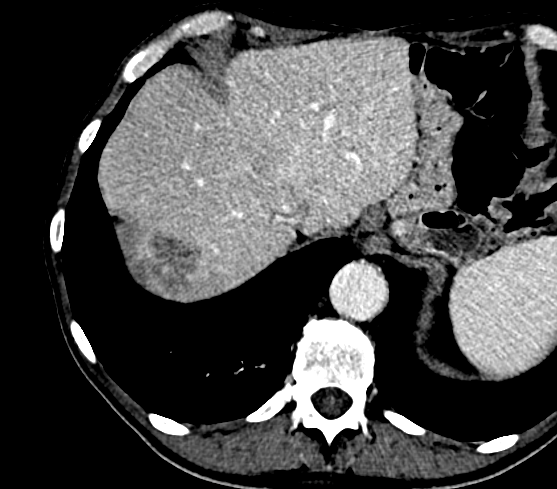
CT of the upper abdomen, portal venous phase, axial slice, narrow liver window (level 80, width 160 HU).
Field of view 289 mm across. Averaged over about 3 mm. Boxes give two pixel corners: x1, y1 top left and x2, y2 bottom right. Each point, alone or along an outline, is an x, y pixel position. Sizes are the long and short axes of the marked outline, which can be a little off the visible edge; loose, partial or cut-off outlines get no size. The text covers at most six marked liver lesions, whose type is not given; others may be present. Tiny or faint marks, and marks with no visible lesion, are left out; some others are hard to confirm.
- Findings: There is a rounded hypoattenuating lesion in the right lobe, measuring about 35 x 34 mm.
- Appearance: It is hypoattenuating to the liver parenchyma by about 25 HU (70 versus 95 HU).
- Position: Its bounding box is x1=135 y1=233 x2=199 y2=295.
- Impression: Rounded hypoattenuating lesion in the right lobe, up to 3.5 cm here.